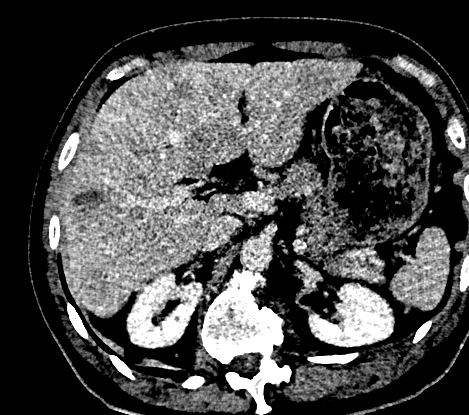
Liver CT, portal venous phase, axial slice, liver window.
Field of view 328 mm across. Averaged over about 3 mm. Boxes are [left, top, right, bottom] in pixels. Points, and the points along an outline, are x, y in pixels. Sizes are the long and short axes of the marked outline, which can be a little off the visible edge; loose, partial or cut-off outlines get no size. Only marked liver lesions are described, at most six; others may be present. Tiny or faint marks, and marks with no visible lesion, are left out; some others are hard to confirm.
On this image: At least five marked liver lesions are seen on this slice. (1) Large heterogeneously enhancing lesion mainly in the right lobe, at (115, 224). (2) Oval mildly hypoattenuating lesion, 39 x 24 mm, mainly in the left lobe, outline 219,128 227,128 235,131 240,137 241,146 237,149 223,153 218,159 214,161 207,163 199,161 187,148 186,142 189,136 193,132 201,132 207,129 214,129 216,131. (3) Faintly hypoattenuating focal lesion, in the right liver lobe, at (95, 285). (4) Hypoattenuating focal lesion, in the left liver lobe, at (182, 90). (5) Hypoattenuating lesion, in the right liver lobe, at (91, 148). Lesion 1 ranges from about 45 to 115 HU. Its outline is notched, as when neighboring lesions touch.
IMPRESSION: Multiple liver lesions in both lobes.